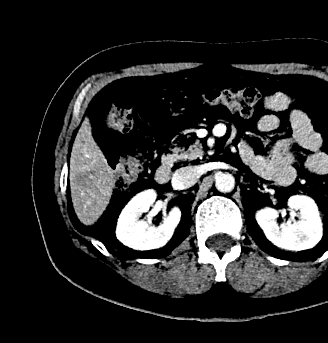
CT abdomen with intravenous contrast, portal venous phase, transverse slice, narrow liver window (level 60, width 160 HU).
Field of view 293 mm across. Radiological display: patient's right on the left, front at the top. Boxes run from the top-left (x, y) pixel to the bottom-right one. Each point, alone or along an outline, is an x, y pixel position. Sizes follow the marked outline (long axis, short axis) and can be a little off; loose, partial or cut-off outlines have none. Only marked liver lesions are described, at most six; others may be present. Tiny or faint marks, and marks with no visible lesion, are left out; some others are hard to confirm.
{"findings": "This slice shows a round faintly hypoattenuating lesion in the right liver lobe. It is larger on the slices below.", "appearance": "It is hypoattenuating to the liver parenchyma by about 15 HU (60 versus 75 HU).", "position": "It lies at (84, 179).", "impression": "Round faintly hypoattenuating lesion in the right liver lobe on this slice."}